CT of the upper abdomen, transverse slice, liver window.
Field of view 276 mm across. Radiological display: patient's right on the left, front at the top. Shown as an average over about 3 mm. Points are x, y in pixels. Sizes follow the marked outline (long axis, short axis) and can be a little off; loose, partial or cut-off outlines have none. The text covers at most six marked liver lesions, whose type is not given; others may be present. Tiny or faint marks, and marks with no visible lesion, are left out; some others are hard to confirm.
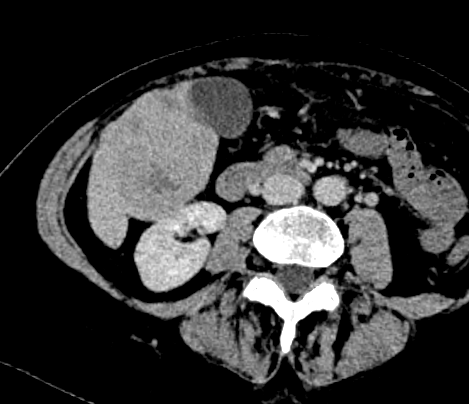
FINDINGS: At least two marked liver lesions are seen on this slice. (1) Faintly hypoattenuating mass in the right hepatic lobe, at (156, 188). This slice passes near its lower end. (2) Hypoattenuating lesion, 11 by 8 mm, in the right hepatic lobe, anteriorly, at (168, 100). Lesion 1 is hypoattenuating to the liver parenchyma by about 10 HU (65 versus 75 HU).
Conclusion: Multiple liver lesions in the right lobe.